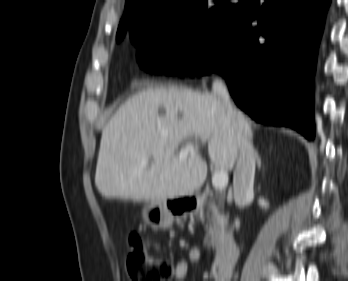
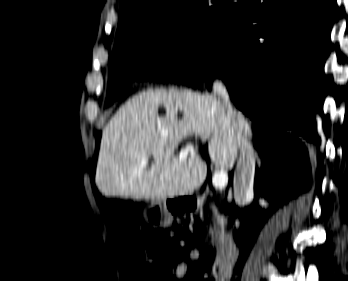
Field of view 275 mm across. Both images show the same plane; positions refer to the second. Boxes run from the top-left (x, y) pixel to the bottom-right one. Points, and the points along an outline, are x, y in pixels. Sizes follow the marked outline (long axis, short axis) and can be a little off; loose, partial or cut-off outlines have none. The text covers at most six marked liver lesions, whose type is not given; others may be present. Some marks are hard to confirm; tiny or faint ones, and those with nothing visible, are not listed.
Portal venous CT of the liver, sagittal reformatted image, soft-tissue window, then liver window.
On this image: Two marked liver lesions are seen on this plane. (1) 1.1 x 0.7 cm hypoattenuating focal lesion in the liver, outline 159,104 162,104 162,106 165,107 164,116 159,116 159,114 157,113 157,107 159,106. (2) Hypoattenuating lesion, 0.8 x 0.5 cm, in the liver, outline 177,111 182,111 182,119 177,119. At this size, lesion 2 is too small to characterize. Lesion 1 measures about 25 HU against about 105 HU in the liver around it. It is well circumscribed.
IMPRESSION: Two liver lesions, the largest 1.1 cm on this plane.